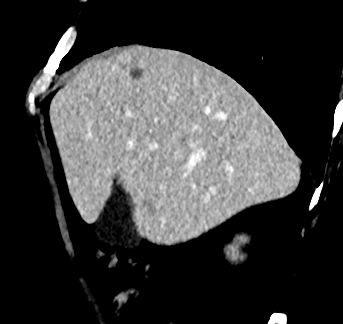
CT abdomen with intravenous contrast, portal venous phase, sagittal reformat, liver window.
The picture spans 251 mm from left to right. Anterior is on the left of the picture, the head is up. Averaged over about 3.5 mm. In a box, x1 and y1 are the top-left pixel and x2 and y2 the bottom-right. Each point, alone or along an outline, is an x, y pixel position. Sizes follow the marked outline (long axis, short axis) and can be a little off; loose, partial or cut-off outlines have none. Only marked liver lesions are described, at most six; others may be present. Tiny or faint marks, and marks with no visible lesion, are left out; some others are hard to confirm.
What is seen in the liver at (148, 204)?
Hypoattenuating lesion in the right liver lobe, about 1.2 x 0.7 cm. It measures about 85 HU against about 105 HU in the liver around it.
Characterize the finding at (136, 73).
Hypoattenuating focal lesion in the right lobe, about 0.9 cm. At this size it is too small to characterize.